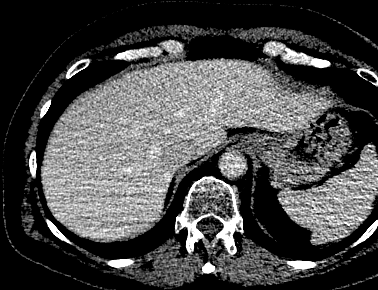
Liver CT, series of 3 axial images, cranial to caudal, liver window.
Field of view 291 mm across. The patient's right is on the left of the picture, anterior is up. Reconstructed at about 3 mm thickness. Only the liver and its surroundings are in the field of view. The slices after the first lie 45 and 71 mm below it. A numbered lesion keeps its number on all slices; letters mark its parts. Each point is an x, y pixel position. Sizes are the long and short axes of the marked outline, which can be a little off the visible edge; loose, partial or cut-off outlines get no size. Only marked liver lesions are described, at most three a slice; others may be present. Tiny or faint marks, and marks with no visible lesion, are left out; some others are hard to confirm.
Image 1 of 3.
No focal liver lesion is marked on this slice. The liver measures about 100 HU.
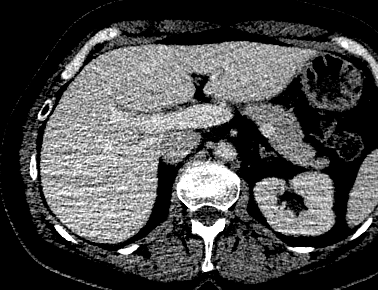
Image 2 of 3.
No marked lesion here. The liver measures about 100 HU.
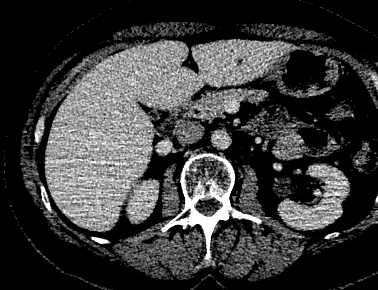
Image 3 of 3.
(1) A hypoattenuating focal lesion is seen in the left lobe; it measures about 6 mm on this slice. At this size it is too small to characterize. Location on the image: (239, 61).
Impression: One liver lesion is marked in the scan in the left lobe.